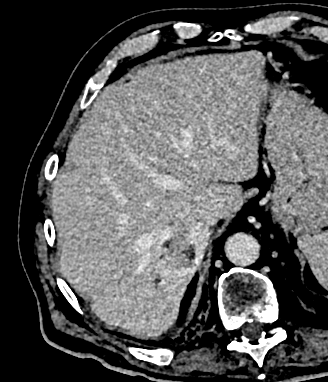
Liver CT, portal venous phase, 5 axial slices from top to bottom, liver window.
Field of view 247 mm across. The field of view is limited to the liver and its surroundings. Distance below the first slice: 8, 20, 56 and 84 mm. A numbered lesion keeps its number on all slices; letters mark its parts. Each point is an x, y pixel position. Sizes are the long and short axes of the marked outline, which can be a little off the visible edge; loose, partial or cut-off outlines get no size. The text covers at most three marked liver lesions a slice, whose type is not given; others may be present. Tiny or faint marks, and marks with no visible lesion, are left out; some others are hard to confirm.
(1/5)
(1) A hypoattenuating mass lesion is seen mainly in the right lobe. It is hypoattenuating to the liver parenchyma by about 25 HU (90 versus 115 HU). It enhances only in part, measuring from about 30 to 110 HU. Position: (178, 252).
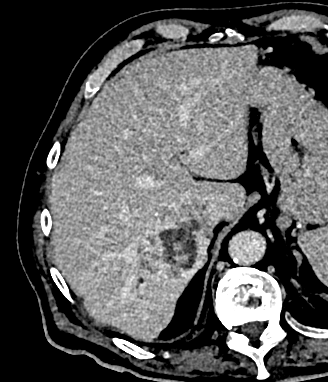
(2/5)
(1) This slice shows a hypoattenuating lesion mainly in the right lobe. It is hypoattenuating to the liver parenchyma by about 50 HU (60 versus 110 HU). It enhances only in part, measuring from about 20 to 110 HU. Position: (176, 247).
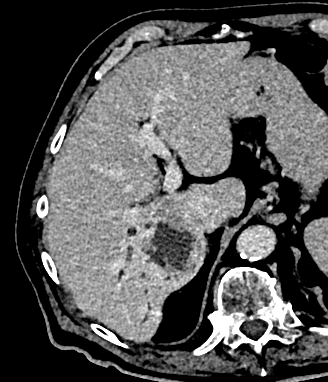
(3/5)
(1) A hypoattenuating lesion is seen mainly in the right lobe. Its attenuation is about 40 HU; the adjacent liver is about 110 HU. It is partially enhancing, ranging from about 15 to 105 HU. Position: (173, 245).
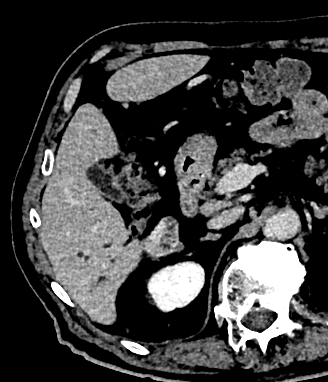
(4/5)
(1) Hypoattenuating lesion in the right liver lobe, abutting the liver capsule. This slice passes near its lower end. It is hypoattenuating to the liver parenchyma by about 25 HU (75 versus 100 HU). It lies at (168, 241).
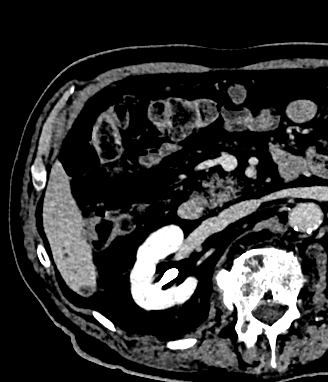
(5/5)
(2) Hypoattenuating focal lesion in the right hepatic lobe, toward the back. This slice passes near its lower end. It lies at (85, 290).
Summary: These slices show two marked liver lesions in the right lobe.